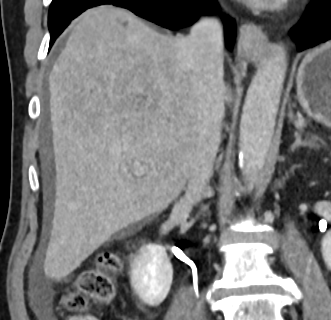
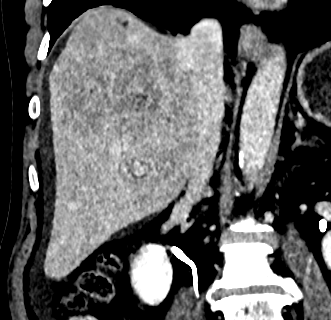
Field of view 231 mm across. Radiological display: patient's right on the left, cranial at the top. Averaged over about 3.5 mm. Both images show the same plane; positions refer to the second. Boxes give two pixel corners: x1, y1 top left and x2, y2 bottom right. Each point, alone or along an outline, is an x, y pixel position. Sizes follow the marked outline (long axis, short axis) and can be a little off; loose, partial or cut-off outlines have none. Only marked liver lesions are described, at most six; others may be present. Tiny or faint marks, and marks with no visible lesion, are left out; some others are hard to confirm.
CT of the upper abdomen, portal venous phase, coronal reformat, shown in an abdominal window and a narrow liver window.
Description: Large slightly hypoattenuating lesion in the right lobe, abutting the liver capsule. It measures about 90 HU against about 105 HU in the liver around it. Position: (113, 84).
IMPRESSION: Large slightly hypoattenuating lesion in the right lobe.